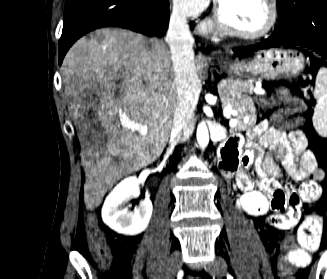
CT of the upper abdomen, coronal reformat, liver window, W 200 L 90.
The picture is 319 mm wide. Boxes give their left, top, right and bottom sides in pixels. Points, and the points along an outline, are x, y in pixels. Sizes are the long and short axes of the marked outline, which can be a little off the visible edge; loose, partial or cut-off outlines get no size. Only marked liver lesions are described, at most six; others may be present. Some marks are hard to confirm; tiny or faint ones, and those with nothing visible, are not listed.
- Findings: There are at least five marked areas on this plane; they are parts of at least two liver lesions. (1a) Large hypoattenuating part, in the right hepatic lobe, at (103, 132). (1b) Hypoattenuating part, 13 by 12 mm, in the right lobe, subcapsular, within left=141, top=37, right=152, bottom=48. (1c) Hypoattenuating part in the right lobe, at (145, 83). (2) Hypoattenuating lesion, in the right liver lobe, at (149, 148). (1d) 9 mm hypoattenuating part in the right liver lobe, within left=96, top=33, right=103, bottom=42.
- Appearance: Part 1a measures about 70 HU against about 100 HU in the liver around it. It is heterogeneous, ranging from about 40 to 105 HU. It could be a cluster of lesions or two adjacent lesions that have merged.
- Impression: Multiple liver lesions in the right lobe. All are hypoattenuating to the liver.